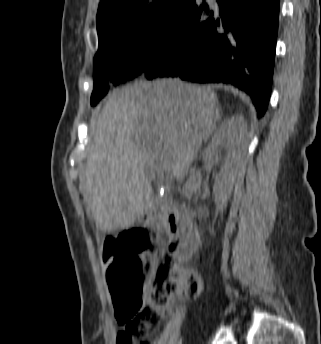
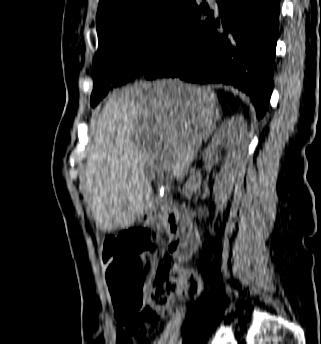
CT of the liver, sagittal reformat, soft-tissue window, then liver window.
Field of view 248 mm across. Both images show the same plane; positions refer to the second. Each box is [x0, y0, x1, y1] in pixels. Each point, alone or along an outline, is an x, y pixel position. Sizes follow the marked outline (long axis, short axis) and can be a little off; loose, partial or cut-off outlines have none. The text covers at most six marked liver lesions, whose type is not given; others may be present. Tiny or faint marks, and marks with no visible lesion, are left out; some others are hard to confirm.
On this image: A large mass lesion is seen mostly in the right hepatic lobe. Position: (172, 122).
Conclusion: Large mass lesion mostly in the right hepatic lobe.